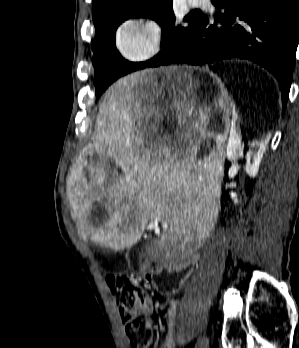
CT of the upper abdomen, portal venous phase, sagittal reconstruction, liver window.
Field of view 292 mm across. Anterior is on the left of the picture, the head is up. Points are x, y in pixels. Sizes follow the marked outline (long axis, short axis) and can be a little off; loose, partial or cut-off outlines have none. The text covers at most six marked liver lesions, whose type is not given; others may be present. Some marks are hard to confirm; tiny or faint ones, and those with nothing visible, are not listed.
There are at least four marked areas on this plane; they are parts of at least three liver lesions. (1) 114 by 102 mm hypoattenuating mass mostly in the right hepatic lobe, at (178, 114). (2) Hypoattenuating lesion, in the liver, at (131, 212). (3a) Hypoattenuating part, in the liver, at (107, 167). Only its margin lies in this plane. (3b) Lobulated hypoattenuating part, in the liver, at (98, 216). Only its margin lies in this plane. Lesion 1 is hypoattenuating to the liver parenchyma by about 40 HU (65 versus 105 HU). It enhances only in part, measuring from about 25 to 95 HU.